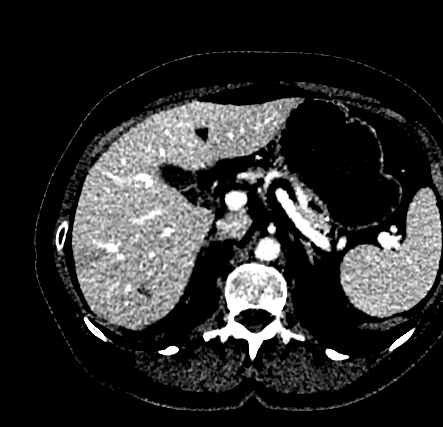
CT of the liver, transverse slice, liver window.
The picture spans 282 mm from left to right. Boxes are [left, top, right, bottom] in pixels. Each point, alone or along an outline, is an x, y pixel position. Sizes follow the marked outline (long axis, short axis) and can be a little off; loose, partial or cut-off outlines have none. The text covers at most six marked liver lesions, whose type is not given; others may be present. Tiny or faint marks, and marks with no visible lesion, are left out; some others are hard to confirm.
This slice shows a hypoattenuating focal lesion in the right liver lobe, toward the back, about 8 by 6 mm. It lies within [139, 286, 150, 296].